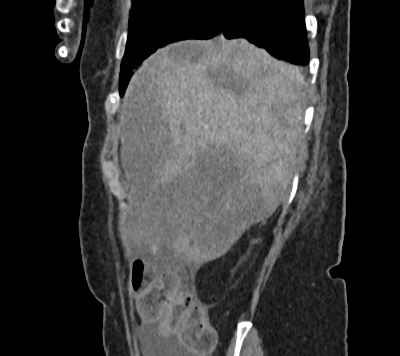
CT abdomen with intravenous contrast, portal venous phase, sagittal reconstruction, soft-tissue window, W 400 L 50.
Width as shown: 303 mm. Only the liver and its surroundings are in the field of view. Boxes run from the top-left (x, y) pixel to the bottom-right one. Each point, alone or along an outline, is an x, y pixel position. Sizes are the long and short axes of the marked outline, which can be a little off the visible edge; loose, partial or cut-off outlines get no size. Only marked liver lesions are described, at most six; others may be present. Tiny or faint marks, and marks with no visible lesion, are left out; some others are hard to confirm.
{"findings": "This plane shows at least five marked areas, which belong to at least two liver lesions. (1a) Large poorly enhancing, hypoattenuating part in the right liver lobe, at (208, 202). (1b) Poorly enhancing, hypoattenuating part in the right liver lobe, at (224, 76). (1c) 3.0 x 1.6 cm oval poorly enhancing, hypoattenuating part in the right lobe, abutting the liver capsule, within (168, 42) to (206, 64). (1d) Ovoid hypoattenuating part, 1.8 x 1.3 cm, in the right lobe, posteriorly, within (270, 99) to (286, 122). (2) Hypoattenuating focal lesion in the right hepatic lobe, at (218, 43).", "appearance": "Part 1a's attenuation is about 35 HU; the adjacent liver is about 75 HU. Its outline is notched, as when neighboring lesions touch.", "impression": "Multiple liver lesions in the right lobe. All are hypoattenuating to the liver."}